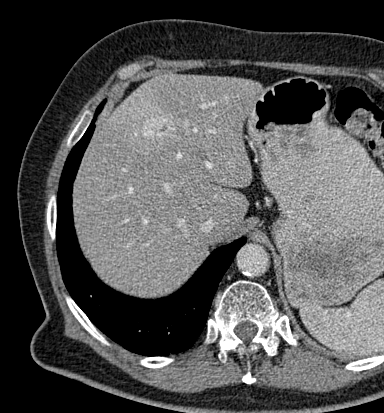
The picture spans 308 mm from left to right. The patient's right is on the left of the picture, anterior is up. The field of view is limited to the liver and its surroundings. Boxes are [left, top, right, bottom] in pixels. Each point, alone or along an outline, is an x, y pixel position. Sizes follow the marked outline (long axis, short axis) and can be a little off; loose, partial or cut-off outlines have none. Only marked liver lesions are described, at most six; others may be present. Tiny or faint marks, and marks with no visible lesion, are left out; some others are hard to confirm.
Abdominal CT, portal venous phase, transverse slice, soft-tissue window.
There is a hyperattenuating focal lesion in the liver. This slice passes near its upper end. Its attenuation is about 130 HU; the adjacent liver is about 100 HU. Location on the image: (151, 128).